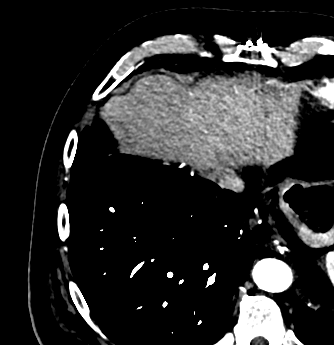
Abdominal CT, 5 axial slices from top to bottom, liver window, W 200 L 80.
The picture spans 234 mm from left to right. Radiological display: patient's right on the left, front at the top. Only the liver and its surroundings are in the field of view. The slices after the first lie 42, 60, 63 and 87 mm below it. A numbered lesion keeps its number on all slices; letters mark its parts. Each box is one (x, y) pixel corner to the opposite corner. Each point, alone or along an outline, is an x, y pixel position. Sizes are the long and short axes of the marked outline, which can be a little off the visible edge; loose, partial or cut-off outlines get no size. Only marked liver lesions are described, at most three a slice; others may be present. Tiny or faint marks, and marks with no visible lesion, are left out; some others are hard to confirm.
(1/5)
No focal liver lesion is marked on this slice. The liver measures about 95 HU.
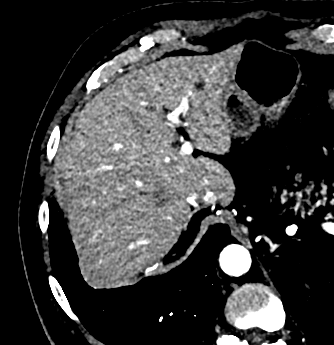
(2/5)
(1) There is a hypoattenuating lesion in the left hepatic lobe, measuring about 0.7 cm. It is too small to characterize. Location on the image: (195, 81) to (203, 89).
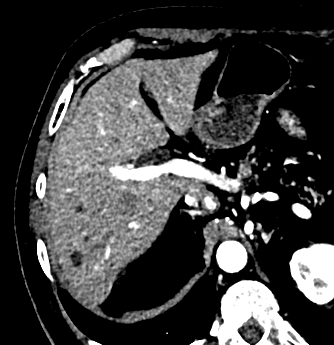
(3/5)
At least two marked liver lesions are seen on this slice. (2) 1.1 x 0.9 cm hypoattenuating lesion in the right lobe, toward the back, within (70, 251) to (82, 266). (3) 0.4 cm hypoattenuating lesion in the right hepatic lobe, posteriorly, within (85, 237) to (88, 241). At this size, lesion 3 is too small to characterize. Lesion 2 measures about 15 HU against about 85 HU in the liver around it. It is well defined.
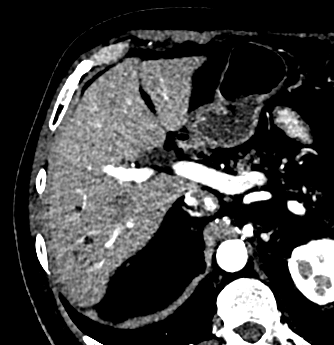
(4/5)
Three focal liver lesions are marked on this slice. (3) Hypoattenuating lesion, 0.6 cm, in the right hepatic lobe, toward the back, within (84, 236) to (92, 243). (2) Hypoattenuating lesion, in the right hepatic lobe, posteriorly, at (76, 254). This slice passes near its lower end. (4) 0.4 cm hypoattenuating focal lesion in the right hepatic lobe, within (76, 206) to (81, 210). Lesions 3 and 4 are too small to characterize.
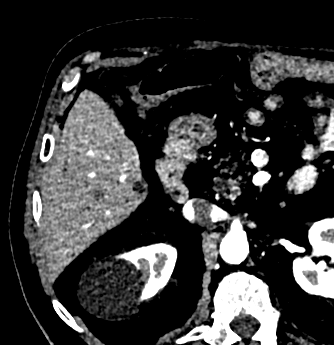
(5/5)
(5) Round hypoattenuating focal lesion in the right liver lobe, abutting the liver capsule, about 1.0 x 0.9 cm. Its attenuation is about 5 HU; the adjacent liver is about 90 HU. Location on the image: (132, 181) to (145, 193).
IMPRESSION: These slices show five marked liver lesions in both lobes. The largest by volume is 1.0 x 1.0 x 0.9 cm in extent (transverse x anteroposterior x craniocaudal), about 0.44 mL.